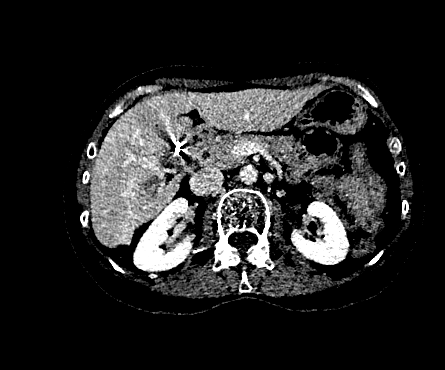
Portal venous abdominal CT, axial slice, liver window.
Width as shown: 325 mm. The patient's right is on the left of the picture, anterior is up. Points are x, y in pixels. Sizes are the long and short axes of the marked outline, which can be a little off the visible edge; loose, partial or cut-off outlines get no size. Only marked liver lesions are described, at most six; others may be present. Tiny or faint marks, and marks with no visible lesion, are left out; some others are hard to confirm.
Findings: A hypoattenuating lesion is seen in the right liver lobe. This slice passes near its upper end. Its attenuation is about 80 HU; the adjacent liver is about 120 HU. Location on the image: (151, 185).
Conclusion: Hypoattenuating lesion in the right liver lobe.